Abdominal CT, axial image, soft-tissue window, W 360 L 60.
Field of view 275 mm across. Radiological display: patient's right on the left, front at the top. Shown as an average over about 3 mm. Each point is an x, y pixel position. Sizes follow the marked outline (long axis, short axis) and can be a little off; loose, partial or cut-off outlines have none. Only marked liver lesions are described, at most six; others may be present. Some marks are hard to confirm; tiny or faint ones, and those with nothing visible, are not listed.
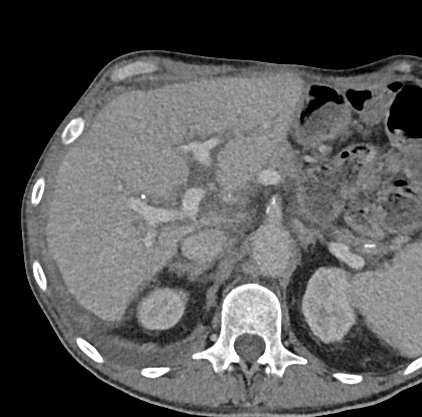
Findings: Hypoattenuating focal lesion in the right hepatic lobe, about 4 mm. At this size it is too small to characterize. Position: (135, 224).
Conclusion: Hypoattenuating focal lesion in the right hepatic lobe, up to 4 mm here.